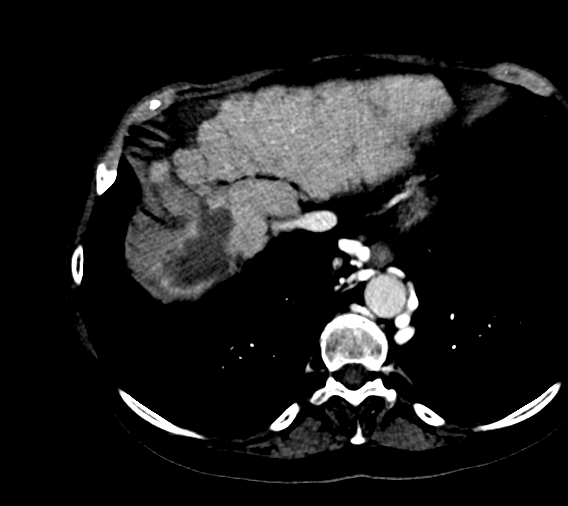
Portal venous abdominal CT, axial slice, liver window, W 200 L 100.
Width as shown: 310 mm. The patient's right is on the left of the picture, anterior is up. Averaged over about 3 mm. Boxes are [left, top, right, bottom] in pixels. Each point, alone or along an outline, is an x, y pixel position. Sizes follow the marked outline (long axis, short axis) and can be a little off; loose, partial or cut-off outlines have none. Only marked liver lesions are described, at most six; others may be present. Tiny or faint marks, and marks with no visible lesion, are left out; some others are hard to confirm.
This slice shows a poorly enhancing, hypoattenuating lesion in the right lobe, about 50 by 31 mm. Its attenuation is about 45 HU; the adjacent liver is about 105 HU. Its outline runs through 205,209 224,209 229,213 232,220 228,240 227,270 219,277 191,287 183,288 175,286 164,274 162,260 171,247 195,231 199,214.